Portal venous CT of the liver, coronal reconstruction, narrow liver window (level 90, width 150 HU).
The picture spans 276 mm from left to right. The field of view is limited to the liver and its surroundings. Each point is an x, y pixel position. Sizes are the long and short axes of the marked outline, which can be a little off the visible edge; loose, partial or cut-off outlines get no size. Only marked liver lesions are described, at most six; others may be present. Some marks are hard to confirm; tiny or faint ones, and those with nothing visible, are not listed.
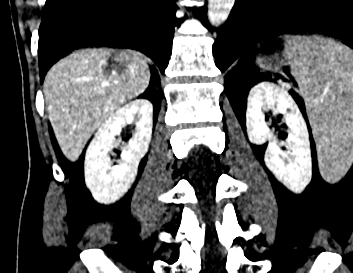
Description: This plane shows a hypoattenuating lesion in the right lobe, about 2.1 x 1.7 cm. Its attenuation is about 70 HU; the adjacent liver is about 115 HU.
Impression: Hypoattenuating lesion in the right lobe, 2.1 cm on this plane.